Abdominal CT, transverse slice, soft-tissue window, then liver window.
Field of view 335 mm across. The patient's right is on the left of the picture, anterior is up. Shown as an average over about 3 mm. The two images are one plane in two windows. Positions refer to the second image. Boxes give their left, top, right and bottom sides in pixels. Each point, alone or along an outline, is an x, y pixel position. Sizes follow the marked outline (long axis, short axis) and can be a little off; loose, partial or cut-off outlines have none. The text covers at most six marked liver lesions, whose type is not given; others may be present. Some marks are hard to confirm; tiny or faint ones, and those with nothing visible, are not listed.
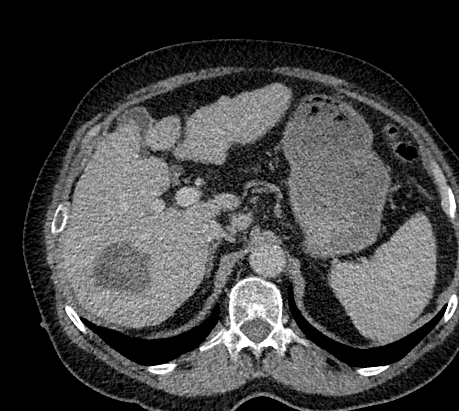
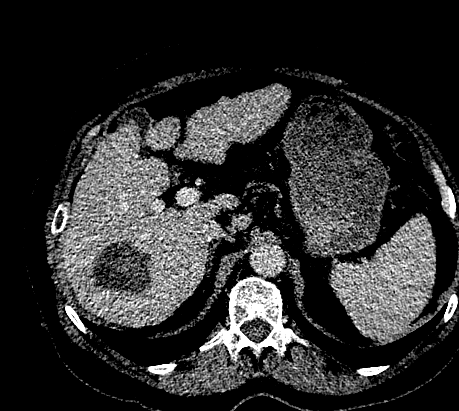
A hypoattenuating mass lesion is seen in the right lobe, toward the back; it measures about 45 by 42 mm on this slice. It measures about 30 HU against about 80 HU in the liver around it. Its edge follows (121, 242) (127, 242) (142, 253) (149, 256) (150, 283) (149, 286) (142, 292) (121, 292) (109, 288) (104, 288) (94, 283) (92, 272) (97, 255) (106, 246) (112, 243).